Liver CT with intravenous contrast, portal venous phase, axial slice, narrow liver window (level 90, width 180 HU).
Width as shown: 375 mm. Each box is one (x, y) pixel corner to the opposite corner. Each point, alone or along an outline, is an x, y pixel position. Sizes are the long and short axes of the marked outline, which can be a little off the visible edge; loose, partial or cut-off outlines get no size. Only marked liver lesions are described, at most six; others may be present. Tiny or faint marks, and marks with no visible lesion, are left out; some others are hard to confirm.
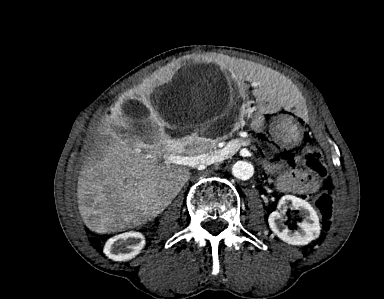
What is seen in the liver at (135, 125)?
Hypoattenuating mass lesion mostly in the right hepatic lobe, about 51 x 42 mm. It measures about 60 HU against about 95 HU in the liver around it.
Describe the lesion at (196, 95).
Round hypoattenuating lesion mostly in the left hepatic lobe, about 90 x 78 mm. It measures about 40 HU against about 100 HU in the liver around it. Its margin is well defined.